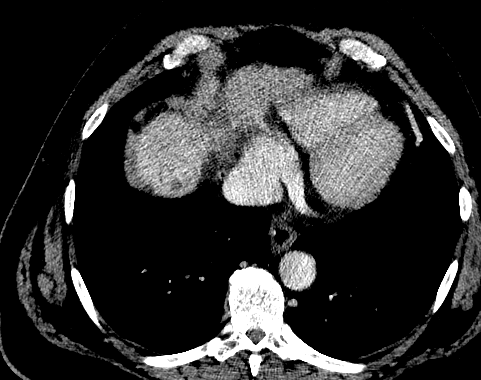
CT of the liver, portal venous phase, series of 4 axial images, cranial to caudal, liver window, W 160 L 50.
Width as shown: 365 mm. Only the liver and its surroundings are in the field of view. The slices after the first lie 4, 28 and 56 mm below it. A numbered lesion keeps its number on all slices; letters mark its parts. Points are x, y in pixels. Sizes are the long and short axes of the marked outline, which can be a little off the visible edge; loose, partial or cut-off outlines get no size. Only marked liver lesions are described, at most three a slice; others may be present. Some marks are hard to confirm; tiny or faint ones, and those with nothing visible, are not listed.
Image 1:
(1) This slice shows a hypoattenuating lesion in the liver, about 9 mm. At this size it is too small to characterize. It lies at (175, 184).
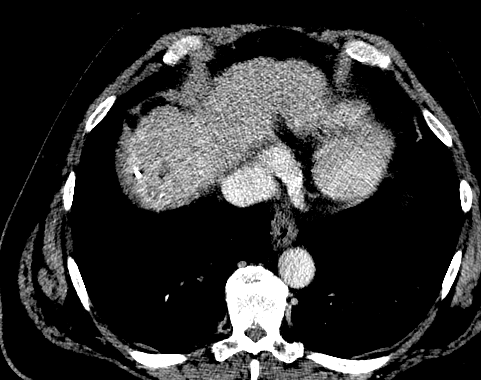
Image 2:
(2) A hypoattenuating focal lesion is seen in the liver; it measures about 12 x 8 mm on this slice. Its attenuation is about 40 HU; the adjacent liver is about 70 HU. Location on the image: (164, 170).
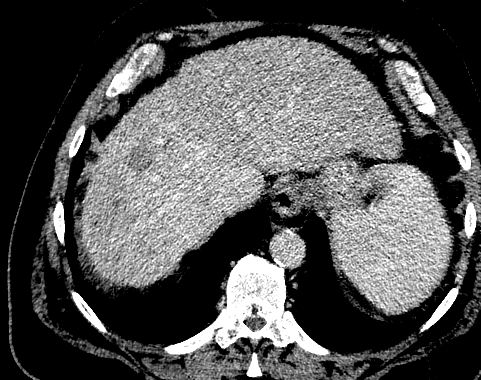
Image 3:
(3) This slice shows a round hypoattenuating focal lesion mostly in the right hepatic lobe, about 22 x 19 mm. It is hypoattenuating to the liver parenchyma by about 20 HU (55 versus 75 HU).
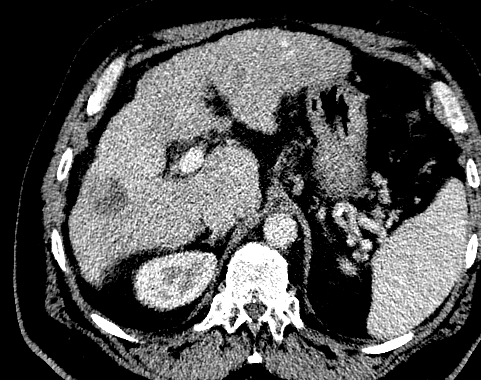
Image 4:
(4) Hypoattenuating lesion in the right liver lobe. Its attenuation is about 50 HU; the adjacent liver is about 75 HU. Position: (107, 197).
Summary: Four marked liver lesions are seen on these slices.